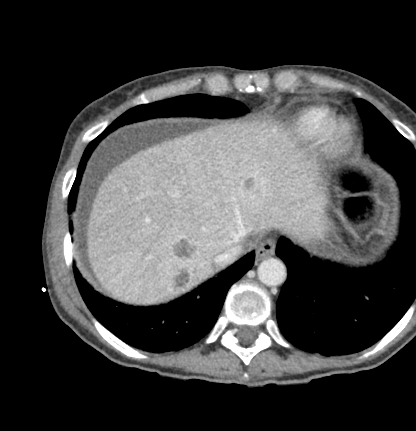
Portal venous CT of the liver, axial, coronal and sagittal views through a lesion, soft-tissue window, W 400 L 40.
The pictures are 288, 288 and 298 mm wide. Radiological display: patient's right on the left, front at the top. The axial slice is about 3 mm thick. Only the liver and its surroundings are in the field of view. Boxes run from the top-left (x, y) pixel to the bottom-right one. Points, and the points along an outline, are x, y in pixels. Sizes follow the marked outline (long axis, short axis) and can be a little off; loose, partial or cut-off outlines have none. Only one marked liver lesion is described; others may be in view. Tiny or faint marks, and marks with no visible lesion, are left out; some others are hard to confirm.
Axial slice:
There is a rounded hypoattenuating lesion in the right lobe, measuring about 14 x 12 mm. Its attenuation is about 60 HU; the adjacent liver is about 130 HU. Location on the image: (174, 240) to (193, 257).
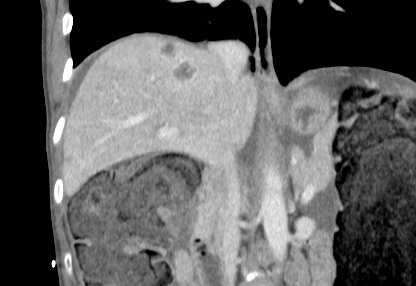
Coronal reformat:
14 x 12 mm. It lies within (174, 62) to (193, 80).
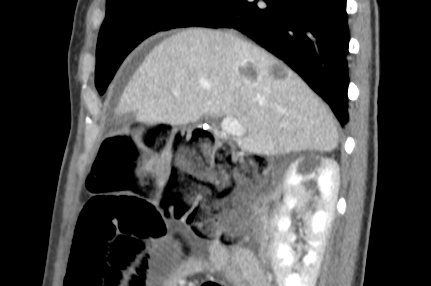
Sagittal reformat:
13 x 12 mm. It lies within (240, 62) to (257, 80).
Impression: The lesion spans 14 mm transverse, 13 mm anteroposterior and 13 mm craniocaudal, volume about 1 mL.